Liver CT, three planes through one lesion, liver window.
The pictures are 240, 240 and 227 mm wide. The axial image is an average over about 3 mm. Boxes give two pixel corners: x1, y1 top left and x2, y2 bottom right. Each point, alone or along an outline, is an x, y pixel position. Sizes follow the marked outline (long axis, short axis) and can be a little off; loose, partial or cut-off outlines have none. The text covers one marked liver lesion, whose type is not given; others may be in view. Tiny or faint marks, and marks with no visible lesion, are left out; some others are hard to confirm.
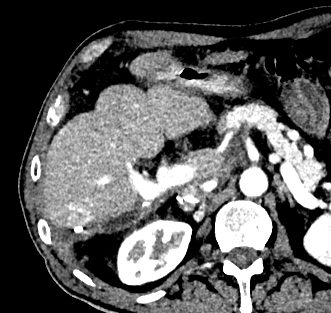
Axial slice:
Hyperattenuating lesion in the right lobe, toward the back. Its attenuation is about 110 HU; the adjacent liver is about 85 HU. It lies at (83, 217).
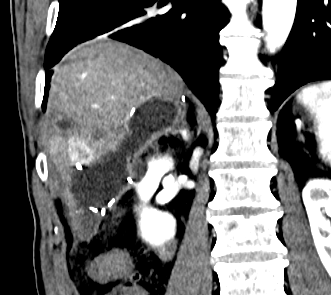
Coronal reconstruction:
Location on the image: (83, 154).
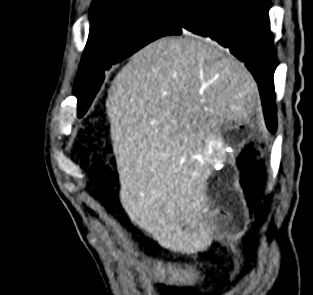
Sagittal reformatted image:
Position: (217, 152).
Conclusion: Hyperattenuating lesion in the right lobe.